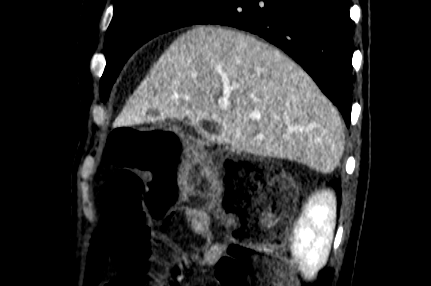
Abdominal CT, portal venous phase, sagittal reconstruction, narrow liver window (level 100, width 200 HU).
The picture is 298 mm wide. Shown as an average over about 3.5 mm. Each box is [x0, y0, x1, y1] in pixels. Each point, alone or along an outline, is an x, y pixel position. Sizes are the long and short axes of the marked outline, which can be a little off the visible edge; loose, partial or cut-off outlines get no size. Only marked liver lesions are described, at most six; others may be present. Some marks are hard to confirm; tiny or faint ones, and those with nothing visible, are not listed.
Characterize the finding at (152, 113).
Hypoattenuating focal lesion in the liver, about 8 x 5 mm.
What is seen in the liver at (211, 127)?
Ovoid poorly enhancing, hypoattenuating lesion in the right hepatic lobe, about 16 x 11 mm. It measures about 55 HU against about 120 HU in the liver around it. It is well circumscribed.